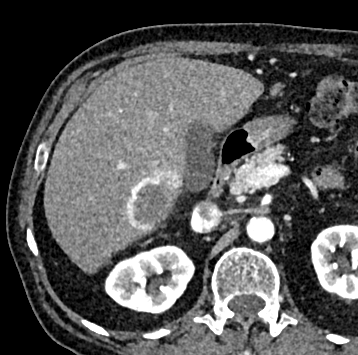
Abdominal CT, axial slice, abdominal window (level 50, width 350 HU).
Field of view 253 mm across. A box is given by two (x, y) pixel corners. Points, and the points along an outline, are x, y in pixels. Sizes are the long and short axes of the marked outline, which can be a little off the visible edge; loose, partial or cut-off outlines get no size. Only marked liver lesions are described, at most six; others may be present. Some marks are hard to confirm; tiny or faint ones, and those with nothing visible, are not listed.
- Findings: Hypoattenuating mass lesion mostly in the right hepatic lobe. It is larger on the slices above.
- Appearance: It is hypoattenuating to the liver parenchyma by about 35 HU (50 versus 85 HU).
- Position: (151, 200).
- Impression: Hypoattenuating mass lesion mostly in the right hepatic lobe on this slice.